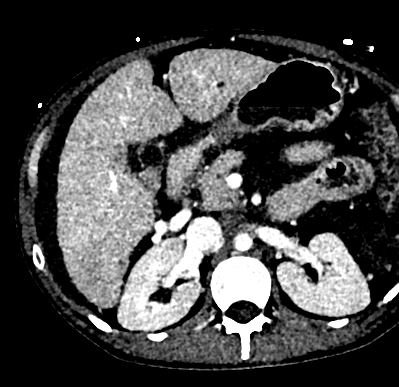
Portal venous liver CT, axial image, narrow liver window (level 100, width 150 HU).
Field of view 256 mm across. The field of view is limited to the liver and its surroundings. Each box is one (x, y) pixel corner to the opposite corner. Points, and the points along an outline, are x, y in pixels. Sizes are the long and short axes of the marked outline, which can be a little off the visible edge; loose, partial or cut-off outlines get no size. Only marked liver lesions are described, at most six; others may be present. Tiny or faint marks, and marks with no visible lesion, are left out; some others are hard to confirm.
Description: There is a hypoattenuating lesion in the left liver lobe, measuring about 4 mm. It is too small to characterize. It lies within (217, 82) to (223, 87).
Conclusion: Hypoattenuating lesion in the left liver lobe, 4 mm on this slice.